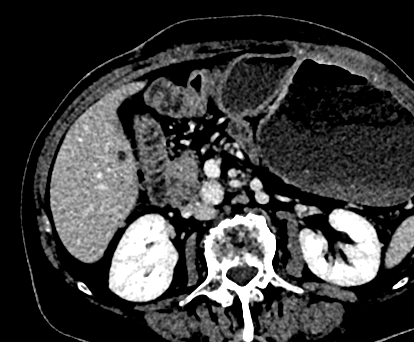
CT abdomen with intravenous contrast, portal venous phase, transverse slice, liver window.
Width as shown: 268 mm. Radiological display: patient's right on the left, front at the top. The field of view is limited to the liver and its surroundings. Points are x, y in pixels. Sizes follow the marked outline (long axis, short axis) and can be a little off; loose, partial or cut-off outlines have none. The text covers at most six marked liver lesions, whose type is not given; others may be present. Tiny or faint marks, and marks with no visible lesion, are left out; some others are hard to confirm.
A hypoattenuating lesion is seen in the right lobe; it measures about 7 mm on this slice. It is too small to characterize. It lies at (122, 155).